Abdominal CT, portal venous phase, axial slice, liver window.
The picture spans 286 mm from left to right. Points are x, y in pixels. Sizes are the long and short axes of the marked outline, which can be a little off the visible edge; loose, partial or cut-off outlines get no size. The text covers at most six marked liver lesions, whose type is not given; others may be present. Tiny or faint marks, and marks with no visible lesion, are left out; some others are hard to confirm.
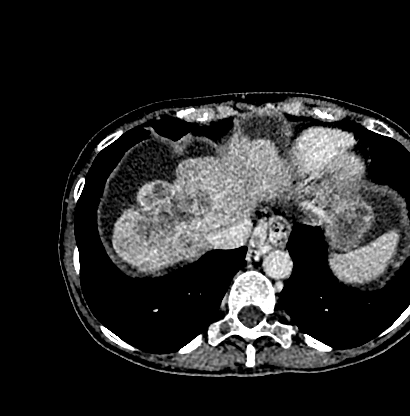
There is a large hypoattenuating lesion in the liver. It measures about 85 HU against about 105 HU in the liver around it. It enhances unevenly, from about 50 to 120 HU. Location on the image: (170, 212).